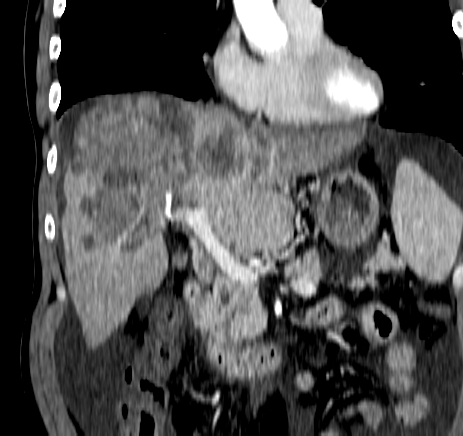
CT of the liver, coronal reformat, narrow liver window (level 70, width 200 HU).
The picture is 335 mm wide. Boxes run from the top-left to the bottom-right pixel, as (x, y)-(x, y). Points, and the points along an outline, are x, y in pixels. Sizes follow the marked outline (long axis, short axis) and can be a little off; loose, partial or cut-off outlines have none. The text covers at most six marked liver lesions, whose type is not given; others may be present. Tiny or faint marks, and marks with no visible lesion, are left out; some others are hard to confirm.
Large hypoattenuating mass lesion mostly in the right hepatic lobe. Its attenuation is about 55 HU; the adjacent liver is about 80 HU. Its outline is notched, as when neighboring lesions touch. Location on the image: (139, 166).